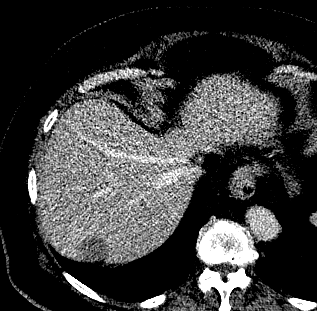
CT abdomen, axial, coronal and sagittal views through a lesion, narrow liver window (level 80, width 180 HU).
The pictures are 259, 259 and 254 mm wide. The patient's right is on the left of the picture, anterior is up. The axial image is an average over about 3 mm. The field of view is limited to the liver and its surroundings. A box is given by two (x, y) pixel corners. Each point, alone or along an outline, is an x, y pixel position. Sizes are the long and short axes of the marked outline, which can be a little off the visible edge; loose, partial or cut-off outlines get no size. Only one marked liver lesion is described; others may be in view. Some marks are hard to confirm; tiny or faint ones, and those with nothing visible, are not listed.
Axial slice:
There is a round hypoattenuating lesion in the right hepatic lobe, posteriorly, subcapsular, measuring about 2.4 x 2.3 cm. It is hypoattenuating to the liver parenchyma by about 40 HU (55 versus 95 HU). It lies within (79, 235)-(107, 261).
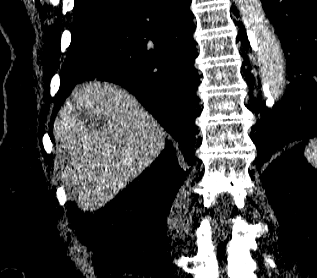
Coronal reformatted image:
2.8 x 1.6 cm. It lies within (74, 108)-(107, 131).
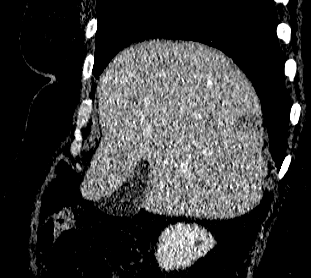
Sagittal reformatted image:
2.2 x 1.8 cm. It lies within (235, 111)-(261, 131).
Impression: The lesion spans 28 mm transverse, 23 mm anteroposterior and 21 mm craniocaudal, volume about 5.3 mL.